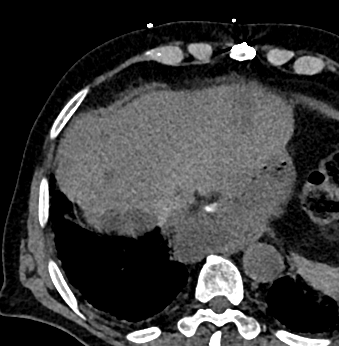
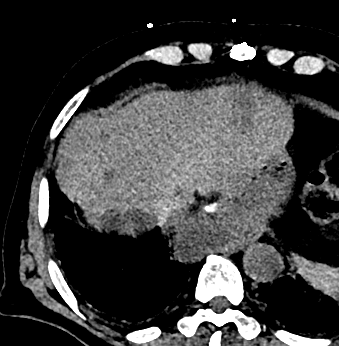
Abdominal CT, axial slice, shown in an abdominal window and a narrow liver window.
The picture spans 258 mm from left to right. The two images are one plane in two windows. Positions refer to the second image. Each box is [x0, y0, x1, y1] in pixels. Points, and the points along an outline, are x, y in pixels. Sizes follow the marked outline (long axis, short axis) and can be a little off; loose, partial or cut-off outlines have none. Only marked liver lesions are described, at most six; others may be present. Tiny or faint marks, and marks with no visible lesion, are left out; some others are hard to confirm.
This slice shows at least three marked liver lesions. (1) Lesion in the right hepatic lobe, at (132, 221). This slice passes near its upper end. (2) Lobulated lesion, in the left liver lobe, at (244, 103). This slice passes near its upper end. (3) Lesion in the right hepatic lobe, at (108, 176). This slice passes near its upper end.